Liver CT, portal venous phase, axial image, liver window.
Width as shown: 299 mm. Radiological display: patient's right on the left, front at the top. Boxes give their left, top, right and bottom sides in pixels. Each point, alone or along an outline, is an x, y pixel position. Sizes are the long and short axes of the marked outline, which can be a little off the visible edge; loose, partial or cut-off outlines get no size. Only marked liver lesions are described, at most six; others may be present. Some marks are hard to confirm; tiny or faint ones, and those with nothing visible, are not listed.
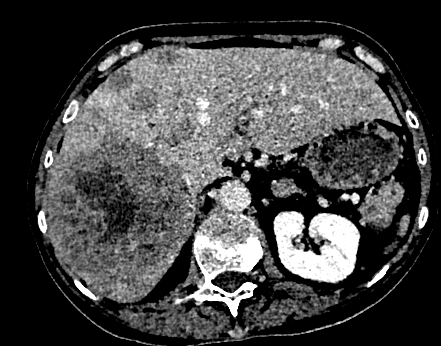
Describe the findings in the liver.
There are at least five marked areas on this slice; they are parts of at least two liver lesions. (1a) Hypoattenuating part, 104 by 88 mm, mostly in the right hepatic lobe, outline (110, 135) (151, 151) (164, 167) (184, 182) (187, 187) (187, 198) (180, 233) (173, 251) (158, 264) (145, 269) (135, 270) (123, 262) (116, 264) (108, 270) (112, 280) (109, 289) (73, 263) (63, 234) (53, 217) (68, 165) (79, 157) (95, 152). (1b) Rounded hypoattenuating part, 17 by 16 mm, in the liver, outline (119, 68) (127, 69) (131, 76) (131, 85) (126, 90) (115, 90) (111, 88) (108, 83) (110, 73). (1c) 17 by 15 mm rounded hypoattenuating part in the liver, outline (139, 91) (147, 91) (154, 94) (156, 100) (152, 109) (142, 110) (133, 107) (133, 95). (2) 14 by 11 mm hypoattenuating focal lesion in the left hepatic lobe, outline (163, 48) (173, 49) (178, 56) (176, 60) (172, 63) (161, 62) (158, 58) (158, 53). (1d) Hypoattenuating part in the liver, at (175, 139).
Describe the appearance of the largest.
Part 1a is hypoattenuating to the liver parenchyma by about 30 HU (55 versus 85 HU). It enhances only in part, measuring from about 20 to 80 HU.